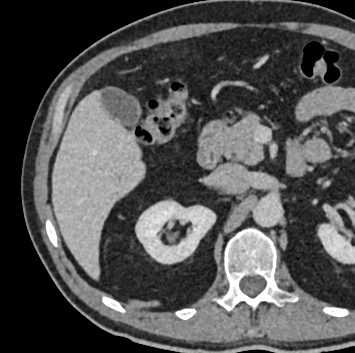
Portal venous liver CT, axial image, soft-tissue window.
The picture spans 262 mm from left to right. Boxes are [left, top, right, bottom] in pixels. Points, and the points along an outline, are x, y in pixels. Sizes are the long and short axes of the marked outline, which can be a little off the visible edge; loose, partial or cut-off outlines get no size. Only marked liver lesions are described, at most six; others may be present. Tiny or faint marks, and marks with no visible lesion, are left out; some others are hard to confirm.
On this image: This slice shows a hypoattenuating lesion in the right hepatic lobe. It measures about 85 HU against about 105 HU in the liver around it. It lies at (118, 177).
Impression: Hypoattenuating lesion in the right hepatic lobe.